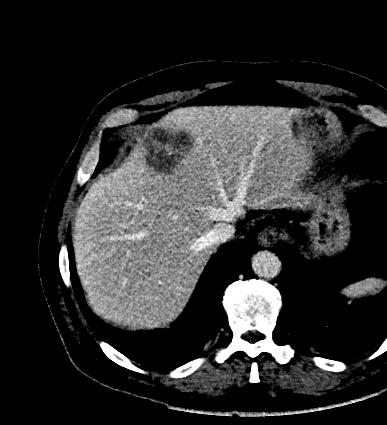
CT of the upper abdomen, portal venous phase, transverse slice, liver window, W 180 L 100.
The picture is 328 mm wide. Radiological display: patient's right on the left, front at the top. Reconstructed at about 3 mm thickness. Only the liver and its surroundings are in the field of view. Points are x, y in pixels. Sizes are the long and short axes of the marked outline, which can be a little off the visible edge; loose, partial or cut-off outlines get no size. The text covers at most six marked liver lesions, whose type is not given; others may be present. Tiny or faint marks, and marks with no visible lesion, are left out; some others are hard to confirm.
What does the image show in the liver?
This slice shows a hypoattenuating, poorly enhancing lesion in the liver, about 45 x 40 mm.
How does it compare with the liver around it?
Its attenuation is about 55 HU; the adjacent liver is about 110 HU.